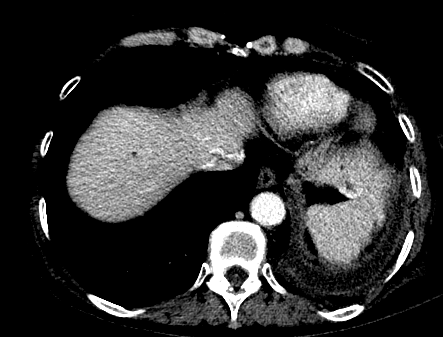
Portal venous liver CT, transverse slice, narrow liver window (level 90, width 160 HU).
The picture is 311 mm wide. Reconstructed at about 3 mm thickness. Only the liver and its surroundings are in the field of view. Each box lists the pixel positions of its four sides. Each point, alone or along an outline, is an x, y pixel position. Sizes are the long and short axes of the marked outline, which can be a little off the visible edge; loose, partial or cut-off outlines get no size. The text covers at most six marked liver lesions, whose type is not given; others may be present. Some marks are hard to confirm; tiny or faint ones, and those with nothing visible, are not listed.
A hypoattenuating lesion is seen in the right liver lobe; it measures about 0.4 cm on this slice. It is too small to characterize. Its bounding box is left=132, top=152, right=136, bottom=156.